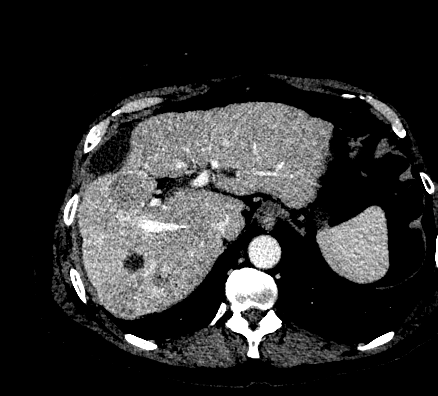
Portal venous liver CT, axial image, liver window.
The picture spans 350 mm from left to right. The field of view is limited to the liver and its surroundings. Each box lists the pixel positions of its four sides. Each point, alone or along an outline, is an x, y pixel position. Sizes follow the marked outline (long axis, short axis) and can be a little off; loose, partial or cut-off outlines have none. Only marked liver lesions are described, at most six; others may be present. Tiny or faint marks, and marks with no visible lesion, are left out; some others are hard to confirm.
This slice shows two marked liver lesions. (1) Rounded slightly hypoattenuating focal lesion, 29 by 28 mm, in the right liver lobe, outline (127, 174) (134, 175) (140, 180) (144, 194) (141, 200) (136, 205) (129, 208) (123, 208) (120, 207) (109, 195) (109, 186) (116, 177). (2) Round hypoattenuating focal lesion in the right lobe, posteriorly, at (134, 262). This slice passes near its upper end. Lesion 1's attenuation is about 90 HU; the adjacent liver is about 105 HU.